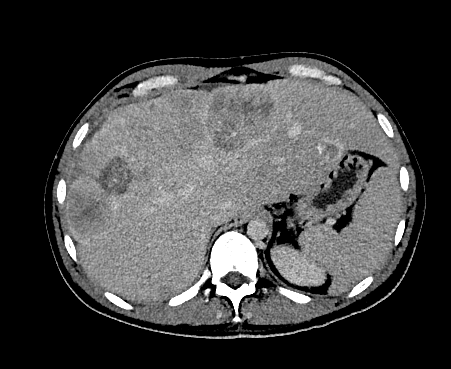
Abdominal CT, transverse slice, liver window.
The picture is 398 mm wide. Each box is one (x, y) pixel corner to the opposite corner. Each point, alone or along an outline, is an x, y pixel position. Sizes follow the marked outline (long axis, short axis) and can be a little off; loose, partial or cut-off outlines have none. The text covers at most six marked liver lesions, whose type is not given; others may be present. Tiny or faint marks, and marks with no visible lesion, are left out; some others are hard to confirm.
This slice shows at least three marked liver lesions. (1) Large heterogeneous lesion in the right hepatic lobe, at (103, 194). (2) Slightly hypoattenuating mass, 65 by 55 mm, in the left liver lobe, within (207, 89) to (273, 150). (3) Faintly hypoattenuating lesion in the left hepatic lobe, at (331, 151).